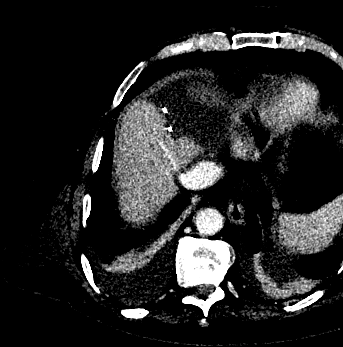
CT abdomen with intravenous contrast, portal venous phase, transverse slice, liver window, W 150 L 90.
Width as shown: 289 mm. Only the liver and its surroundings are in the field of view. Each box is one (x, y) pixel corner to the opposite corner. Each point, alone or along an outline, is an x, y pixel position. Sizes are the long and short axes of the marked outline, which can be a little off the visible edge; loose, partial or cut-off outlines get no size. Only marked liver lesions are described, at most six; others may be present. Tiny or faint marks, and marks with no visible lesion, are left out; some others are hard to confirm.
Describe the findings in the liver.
No marked lesion here. Liver attenuation is about 100 HU.